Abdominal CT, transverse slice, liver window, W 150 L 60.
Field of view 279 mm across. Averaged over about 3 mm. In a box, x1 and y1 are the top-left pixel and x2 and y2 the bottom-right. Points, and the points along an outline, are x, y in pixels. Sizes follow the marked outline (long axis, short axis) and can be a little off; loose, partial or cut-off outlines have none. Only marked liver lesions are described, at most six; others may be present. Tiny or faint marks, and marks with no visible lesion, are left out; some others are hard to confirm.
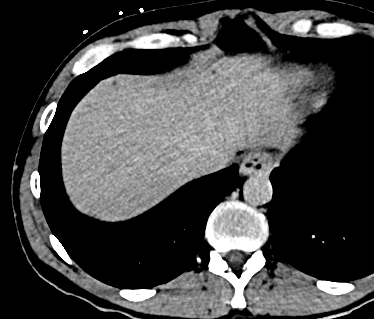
Two focal liver lesions are marked on this slice. (1) 5 mm hypoattenuating lesion in the right lobe, anteriorly, within x1=112 y1=80 x2=117 y2=86. (2) Hypoattenuating lesion, 3 mm, in the left hepatic lobe, within x1=212 y1=70 x2=215 y2=73. At this size, both are too small to characterize.